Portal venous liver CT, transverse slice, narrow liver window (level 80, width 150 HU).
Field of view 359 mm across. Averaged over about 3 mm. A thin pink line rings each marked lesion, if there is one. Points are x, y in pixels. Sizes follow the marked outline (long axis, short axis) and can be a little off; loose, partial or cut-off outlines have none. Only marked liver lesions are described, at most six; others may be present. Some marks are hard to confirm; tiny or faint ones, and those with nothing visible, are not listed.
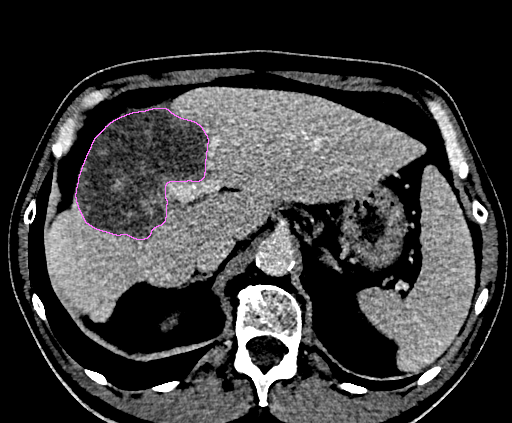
FINDINGS: There is a poorly enhancing, hypoattenuating lesion mostly in the right hepatic lobe, subcapsular, measuring about 104 x 75 mm. Its attenuation is about 40 HU; the adjacent liver is about 95 HU.
Impression: Poorly enhancing, hypoattenuating lesion mostly in the right hepatic lobe, up to 10.4 cm here.